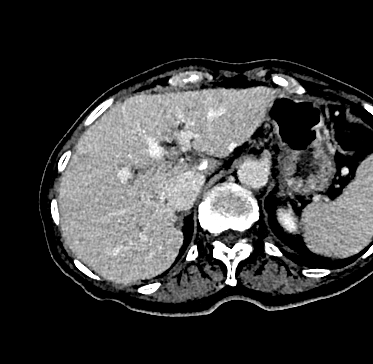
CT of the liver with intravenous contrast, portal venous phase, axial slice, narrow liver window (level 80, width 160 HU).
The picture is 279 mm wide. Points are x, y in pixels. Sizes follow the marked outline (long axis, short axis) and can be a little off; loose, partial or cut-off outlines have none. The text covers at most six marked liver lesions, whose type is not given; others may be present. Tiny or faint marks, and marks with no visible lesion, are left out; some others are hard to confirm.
Description: Two marked liver lesions are seen on this slice. (1) 1.8 x 0.9 cm hypoattenuating focal lesion in the liver, at (195, 159). (2) Hyperattenuating lesion in the liver, subcapsular, at (232, 148). Lesion 1 is hypoattenuating to the liver parenchyma by about 25 HU (75 versus 100 HU).
IMPRESSION: Multiple liver lesions, up to 1.8 cm here.